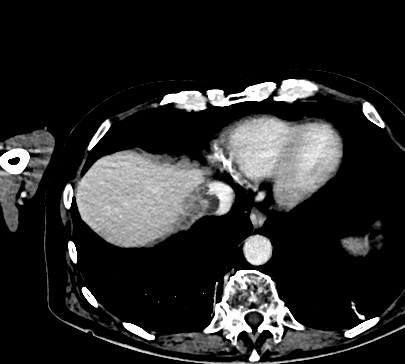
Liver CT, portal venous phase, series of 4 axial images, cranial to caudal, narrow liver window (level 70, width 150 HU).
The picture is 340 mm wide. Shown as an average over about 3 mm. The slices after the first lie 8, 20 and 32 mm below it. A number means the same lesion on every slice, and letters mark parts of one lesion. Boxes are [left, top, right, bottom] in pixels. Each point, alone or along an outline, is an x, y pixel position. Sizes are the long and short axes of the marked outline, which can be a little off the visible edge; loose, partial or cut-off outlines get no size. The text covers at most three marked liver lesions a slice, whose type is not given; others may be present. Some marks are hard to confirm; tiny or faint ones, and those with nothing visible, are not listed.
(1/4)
(1) A hypoattenuating lesion is seen in the liver, abutting the liver capsule. It is larger on the slices below. Its attenuation is about 65 HU; the adjacent liver is about 100 HU. It may consist of adjoining lesions. Position: (193, 205).
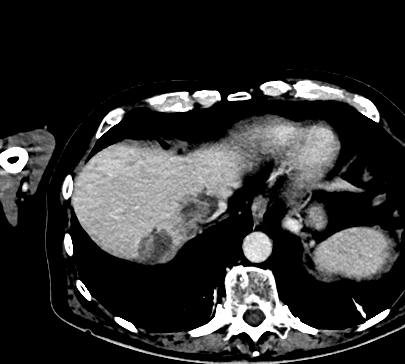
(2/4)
One marked liver lesion appears as two separate parts on this slice. (1a) Lobulated hypoattenuating, poorly enhancing part in the liver, at (192, 209). (1b) 33 by 27 mm hypoattenuating, poorly enhancing part in the right liver lobe, toward the back, subcapsular, within [138, 230, 173, 263]. Part 1a's attenuation is about 55 HU; the adjacent liver is about 90 HU. Its outline is notched, as when neighboring lesions touch.
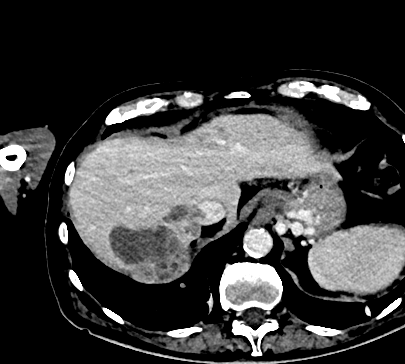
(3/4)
This slice shows two marked areas that join into one lesion outside it. (1a) 69 by 46 mm poorly enhancing, hypoattenuating part in the right hepatic lobe, within [110, 226, 187, 280]. (1b) Lobulated hypoattenuating part in the liver, at (179, 213). Part 1a is hypoattenuating to the liver parenchyma by about 50 HU (45 versus 95 HU).
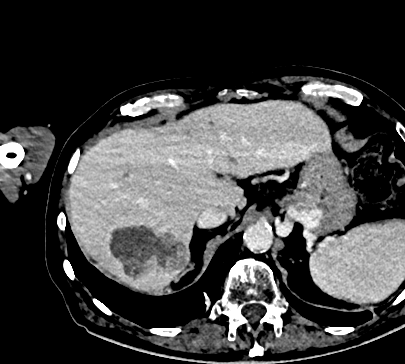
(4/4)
(1) Poorly enhancing, hypoattenuating mass in the right hepatic lobe, about 67 by 43 mm. It is hypoattenuating to the liver parenchyma by about 50 HU (50 versus 100 HU). It lies within [110, 226, 187, 276].
Summary: Marked liver lesions in the right lobe, with areas that join one another between slices.